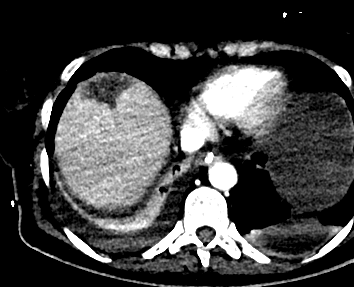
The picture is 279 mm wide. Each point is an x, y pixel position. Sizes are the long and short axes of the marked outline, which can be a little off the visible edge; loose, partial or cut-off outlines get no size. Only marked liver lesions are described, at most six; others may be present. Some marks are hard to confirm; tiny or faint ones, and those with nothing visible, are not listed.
CT of the upper abdomen, portal venous phase, transverse slice, narrow liver window (level 90, width 150 HU).
Findings: Oval hypoattenuating, poorly enhancing mass lesion mainly in the right lobe, about 3.7 x 2.6 cm. It measures about 50 HU against about 125 HU in the liver around it.
Impression: Oval hypoattenuating, poorly enhancing mass lesion mainly in the right lobe, up to 3.7 cm here.